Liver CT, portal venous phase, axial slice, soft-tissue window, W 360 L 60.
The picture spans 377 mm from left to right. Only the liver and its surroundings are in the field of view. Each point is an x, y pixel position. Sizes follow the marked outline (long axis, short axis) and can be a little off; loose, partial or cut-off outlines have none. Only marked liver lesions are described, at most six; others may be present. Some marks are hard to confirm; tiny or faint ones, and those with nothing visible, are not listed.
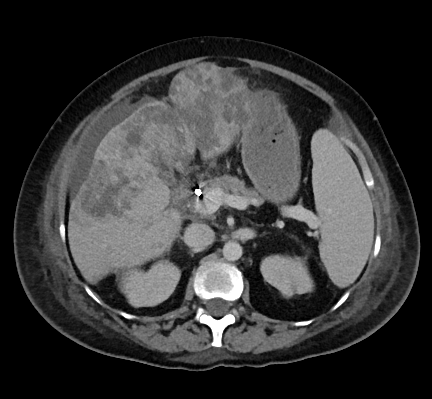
- Findings: This slice shows at least two marked areas that join into one lesion outside it. (1a) Large hypoattenuating part mainly in the left lobe, at (175, 133). (1b) 63 x 54 mm hypoattenuating, poorly enhancing part mainly in the right lobe, at (108, 191).
- Appearance: Part 1a measures about 45 HU against about 70 HU in the liver around it. Its outline is notched, as when neighboring lesions touch.